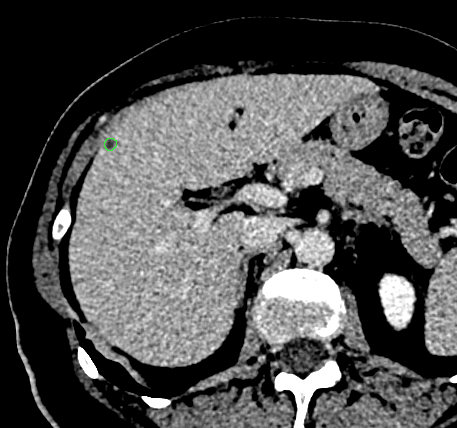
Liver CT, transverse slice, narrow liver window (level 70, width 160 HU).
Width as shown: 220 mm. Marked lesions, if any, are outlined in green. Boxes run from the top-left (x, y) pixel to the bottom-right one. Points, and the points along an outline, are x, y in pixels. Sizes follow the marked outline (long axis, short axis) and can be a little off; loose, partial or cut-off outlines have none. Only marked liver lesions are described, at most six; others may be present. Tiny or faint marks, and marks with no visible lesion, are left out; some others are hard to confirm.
This slice shows a hypoattenuating lesion in the right liver lobe, toward the front, about 6 mm. At this size it is too small to characterize.